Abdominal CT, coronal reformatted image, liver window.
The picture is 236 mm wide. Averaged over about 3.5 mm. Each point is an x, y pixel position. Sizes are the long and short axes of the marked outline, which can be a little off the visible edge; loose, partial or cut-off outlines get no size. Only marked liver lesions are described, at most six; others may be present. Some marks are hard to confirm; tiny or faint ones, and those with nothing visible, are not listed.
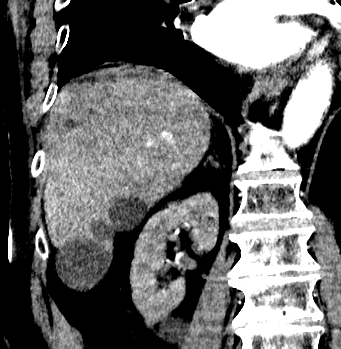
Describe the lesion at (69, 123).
Hypoattenuating lesion in the right hepatic lobe, about 9 x 7 mm.
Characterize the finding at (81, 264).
Hypoattenuating lesion in the right liver lobe, about 79 x 35 mm overall. It measures about 10 HU against about 50 HU in the liver around it. It may consist of adjoining lesions.